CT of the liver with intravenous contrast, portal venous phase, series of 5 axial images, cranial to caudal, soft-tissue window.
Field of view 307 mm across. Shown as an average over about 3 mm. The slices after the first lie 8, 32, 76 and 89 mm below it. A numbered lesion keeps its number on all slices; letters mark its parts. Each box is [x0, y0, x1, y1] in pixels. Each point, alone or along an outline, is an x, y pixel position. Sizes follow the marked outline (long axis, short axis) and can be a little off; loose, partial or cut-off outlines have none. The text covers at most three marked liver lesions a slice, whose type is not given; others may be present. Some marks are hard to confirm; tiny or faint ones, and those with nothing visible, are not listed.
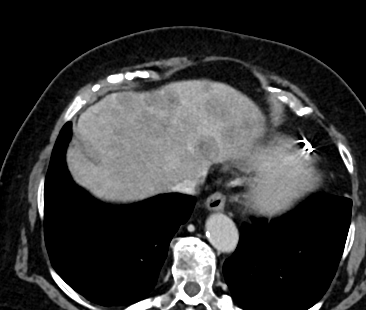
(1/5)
There are at least four marked areas on this slice; they are parts of at least two liver lesions. (1a) Large lobulated faintly hypoattenuating part, mostly in the left hepatic lobe, at (149, 115). This slice passes near its upper end. (1b) Hypoattenuating part, in the left liver lobe, at (215, 107). It is larger on the slices below. (2) Rounded hypoattenuating focal lesion, 23 by 22 mm, in the left lobe, within [194, 136, 219, 159]. Part 1a measures about 80 HU against about 95 HU in the liver around it. It may consist of adjoining lesions.
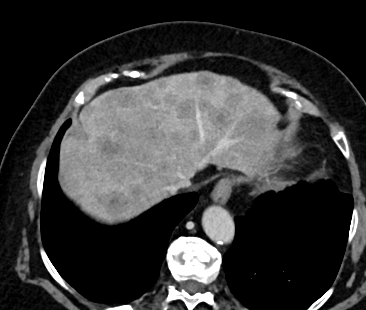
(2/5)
There are at least six marked areas on this slice; they are parts of at least three liver lesions. (1a) Large faintly hypoattenuating part, mostly in the left hepatic lobe, at (251, 126). (1b) Lobulated hypoattenuating part, 38 by 20 mm overall, in the right lobe, within [97, 186, 141, 214]. (3) Ovoid poorly enhancing, hypoattenuating focal lesion, 23 by 17 mm, in the liver, within [97, 136, 122, 157]. Part 1a is hypoattenuating to the liver parenchyma by about 15 HU (85 versus 100 HU). Its outline is notched, as when neighboring lesions touch.
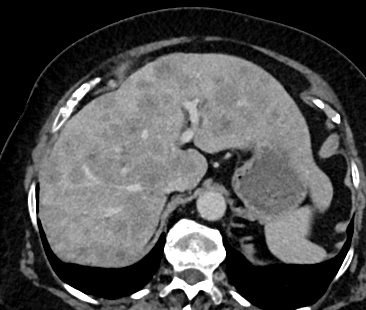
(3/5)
There are at least eight marked areas on this slice; they are parts of at least six liver lesions. (1a) Large slightly hypoattenuating part, in the liver, at (153, 108). (1b) Large slightly hypoattenuating part, in the left hepatic lobe, abutting the liver capsule, at (242, 94). (1c) Hypoattenuating part in the right lobe, posteriorly, subcapsular, at (109, 256). Part 1a's attenuation is about 80 HU; the adjacent liver is about 95 HU. It could be a cluster of lesions or two adjacent lesions that have merged.
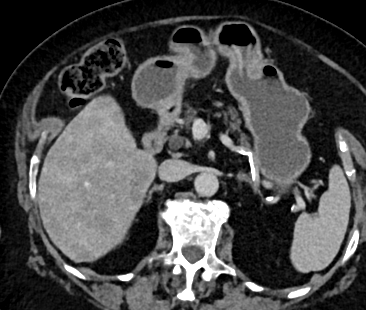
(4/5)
There are at least six marked areas on this slice; they are parts of at least four liver lesions. (1a) Hypoattenuating part, mostly in the right hepatic lobe, at (141, 175). This slice passes near its lower end. (1b) Lobulated hypoattenuating part in the liver, subcapsular, at (106, 104). This slice passes near its lower end. (1c) Hypoattenuating part, in the right lobe, toward the back, abutting the liver capsule, at (79, 253). It is larger on the slices above. Part 1a's attenuation is about 70 HU; the adjacent liver is about 90 HU.
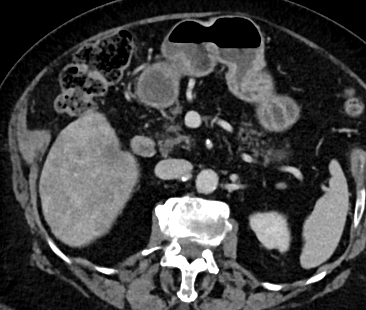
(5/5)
There are at least five marked areas on this slice; they are parts of at least four liver lesions. (4a) Hypoattenuating part, mostly in the right hepatic lobe, at (104, 149). (5) Hypoattenuating lesion, in the right lobe, posteriorly, abutting the liver capsule, at (101, 225). (6) Slightly hypoattenuating lesion, in the right liver lobe, at (107, 196). Part 4a's attenuation is about 70 HU; the adjacent liver is about 90 HU.
IMPRESSION: The scan holds more than 15 marked liver lesions in both lobes.